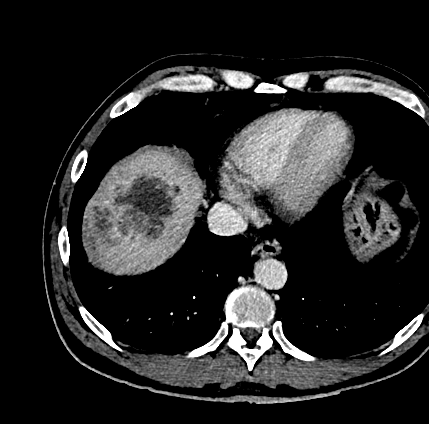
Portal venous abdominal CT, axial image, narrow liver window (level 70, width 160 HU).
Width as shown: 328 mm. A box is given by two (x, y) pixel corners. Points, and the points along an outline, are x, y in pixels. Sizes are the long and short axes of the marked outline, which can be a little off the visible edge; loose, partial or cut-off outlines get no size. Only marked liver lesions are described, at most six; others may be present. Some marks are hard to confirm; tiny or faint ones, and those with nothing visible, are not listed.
Large hypoattenuating lesion mainly in the right lobe. It is larger on the slices below. It measures about 50 HU against about 85 HU in the liver around it. It is partially enhancing, ranging from about 15 to 85 HU. Location on the image: (143, 209).